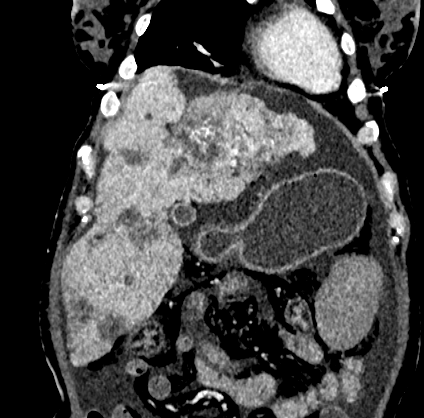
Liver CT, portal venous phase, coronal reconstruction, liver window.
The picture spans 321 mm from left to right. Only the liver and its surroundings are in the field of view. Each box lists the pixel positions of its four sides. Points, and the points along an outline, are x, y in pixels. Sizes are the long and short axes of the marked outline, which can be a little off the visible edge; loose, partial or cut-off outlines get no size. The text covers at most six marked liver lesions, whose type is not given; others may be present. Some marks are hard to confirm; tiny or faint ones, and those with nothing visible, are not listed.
This plane shows at least eight marked areas, which belong to at least six liver lesions. (1a) Large hypoattenuating part, mainly in the left lobe, at (199, 138). (1b) 38 by 29 mm hypoattenuating part in the liver, outline (133, 205) (145, 212) (156, 212) (160, 216) (163, 223) (163, 234) (161, 237) (155, 239) (148, 246) (145, 247) (135, 246) (128, 238) (128, 234) (125, 228) (118, 225) (116, 222) (117, 216) (123, 208). (2a) Poorly enhancing, hypoattenuating part in the right lobe, 50 by 22 mm overall, outline (68, 297) (84, 298) (87, 300) (94, 307) (98, 319) (108, 314) (120, 315) (125, 319) (125, 329) (112, 339) (104, 339) (98, 333) (94, 320) (81, 325) (76, 324) (73, 320) (72, 311) (69, 308). (3) 21 by 13 mm hypoattenuating, poorly enhancing lesion in the liver, outline (123, 149) (140, 150) (145, 154) (147, 160) (144, 164) (141, 165) (127, 164) (121, 155) (121, 150). (2b) Slightly hypoattenuating part in the right liver lobe, at (64, 287). (4) Hypoattenuating lesion, 7 mm, in the liver, outline (127, 276) (132, 277) (132, 281) (130, 284) (126, 284) (124, 281) (125, 277). Lesion 4 is too small to characterize. Part 1a measures about 75 HU against about 100 HU in the liver around it. It enhances unevenly, from about 40 to 110 HU.